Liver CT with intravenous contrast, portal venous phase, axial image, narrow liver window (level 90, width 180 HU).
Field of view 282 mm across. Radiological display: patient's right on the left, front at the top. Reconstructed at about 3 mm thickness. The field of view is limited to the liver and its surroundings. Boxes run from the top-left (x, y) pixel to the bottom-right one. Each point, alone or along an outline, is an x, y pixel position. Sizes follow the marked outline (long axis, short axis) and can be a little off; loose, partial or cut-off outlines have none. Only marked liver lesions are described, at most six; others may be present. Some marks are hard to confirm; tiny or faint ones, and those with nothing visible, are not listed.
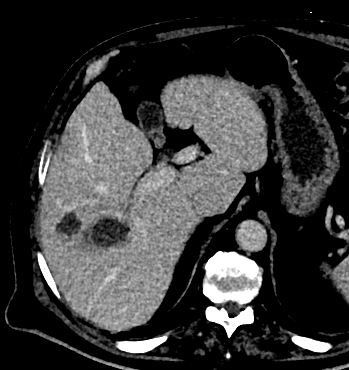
On this image: A large hypoattenuating mass lesion is seen in the right lobe. It is hypoattenuating to the liver parenchyma by about 65 HU (35 versus 100 HU). It enhances only in part, measuring from about 15 to 80 HU. It lies at (102, 233).
Summary: Large hypoattenuating mass lesion in the right lobe on this slice.